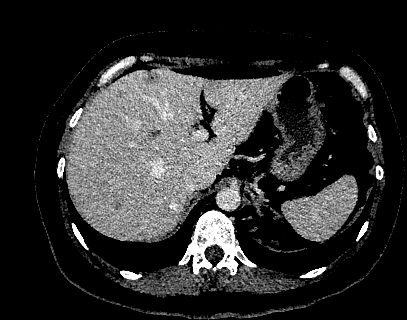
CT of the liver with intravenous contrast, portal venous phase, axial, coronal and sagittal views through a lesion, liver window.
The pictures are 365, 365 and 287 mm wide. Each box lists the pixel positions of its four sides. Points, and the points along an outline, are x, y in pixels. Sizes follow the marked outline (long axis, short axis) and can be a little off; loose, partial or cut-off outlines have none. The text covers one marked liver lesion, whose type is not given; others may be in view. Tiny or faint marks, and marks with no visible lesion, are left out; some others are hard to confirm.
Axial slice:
A hypoattenuating lesion is seen in the liver; it measures about 14 by 11 mm on this slice. It measures about 75 HU against about 100 HU in the liver around it. Outline: (149, 72) (155, 72) (159, 76) (158, 80) (152, 83) (147, 82) (145, 80) (145, 77).
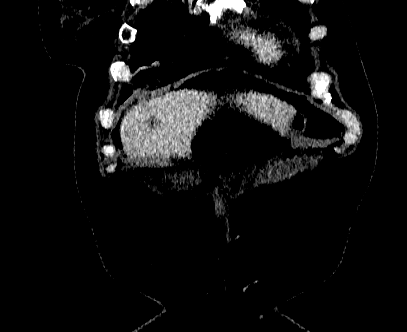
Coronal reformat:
15 by 12 mm. Its edge follows (151, 116) (155, 116) (160, 121) (155, 129) (150, 130) (146, 128) (145, 122).
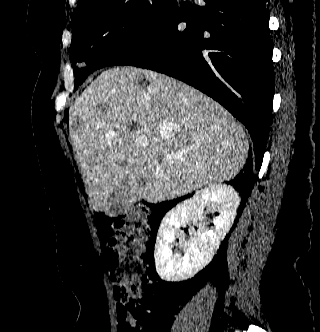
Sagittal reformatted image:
It lies at (77, 123).
IMPRESSION: Hypoattenuating lesion in the liver.